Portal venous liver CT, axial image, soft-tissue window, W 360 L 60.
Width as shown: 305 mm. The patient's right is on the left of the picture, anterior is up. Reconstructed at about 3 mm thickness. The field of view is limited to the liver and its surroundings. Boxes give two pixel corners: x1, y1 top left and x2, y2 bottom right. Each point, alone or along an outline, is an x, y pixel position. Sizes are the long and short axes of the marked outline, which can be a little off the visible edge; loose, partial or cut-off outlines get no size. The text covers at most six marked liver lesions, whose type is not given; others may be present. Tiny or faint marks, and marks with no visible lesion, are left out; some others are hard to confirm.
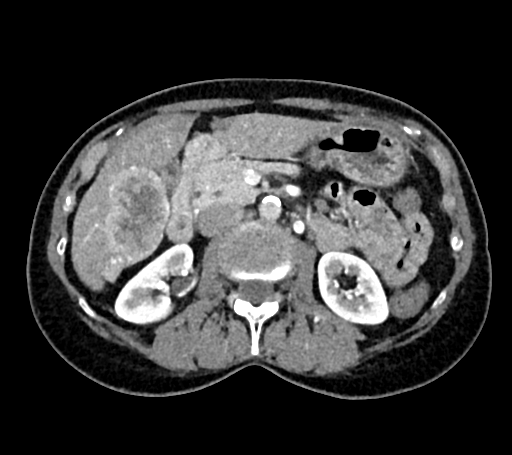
Description: Oval lesion with heterogeneous contrast enhancement in the right liver lobe, subcapsular, about 55 x 37 mm. It ranges from about 45 to 140 HU. Its edge follows 129,169 145,170 151,173 164,191 168,202 168,213 163,223 161,241 158,247 143,260 131,260 119,253 110,234 110,224 107,215 107,199 111,186 114,180.
Summary: Oval lesion with heterogeneous contrast enhancement in the right liver lobe, 5.5 cm on this slice.